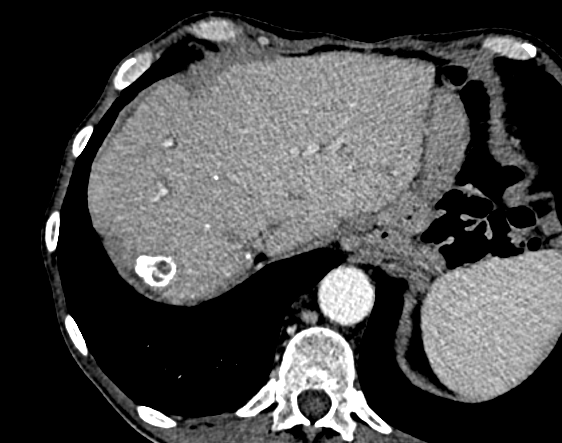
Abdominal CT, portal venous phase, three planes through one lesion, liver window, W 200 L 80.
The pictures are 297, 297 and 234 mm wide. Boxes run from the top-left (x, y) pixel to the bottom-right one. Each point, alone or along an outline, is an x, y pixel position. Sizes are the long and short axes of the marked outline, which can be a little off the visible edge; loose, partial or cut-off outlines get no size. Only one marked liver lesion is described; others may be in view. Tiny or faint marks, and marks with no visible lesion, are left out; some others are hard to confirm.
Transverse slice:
This slice shows a hyperattenuating lesion in the right lobe, about 21 by 17 mm. It is hyperattenuating to the liver parenchyma by about 90 HU (175 versus 85 HU). It contains markedly hyperattenuating material (over 500 HU) at (141, 268). Position: (134, 254) to (172, 286).
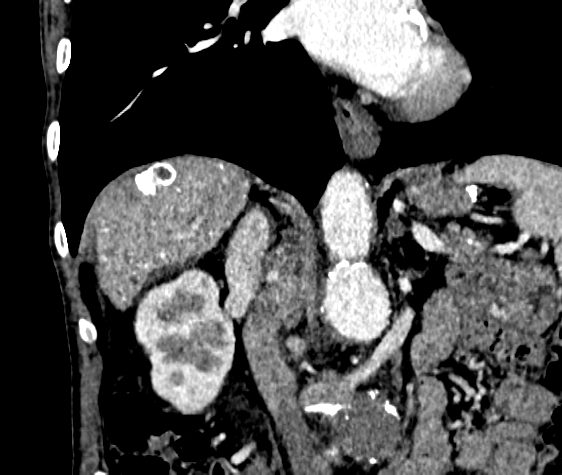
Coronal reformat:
22 by 17 mm. Its bounding box is (134, 163) to (172, 196).
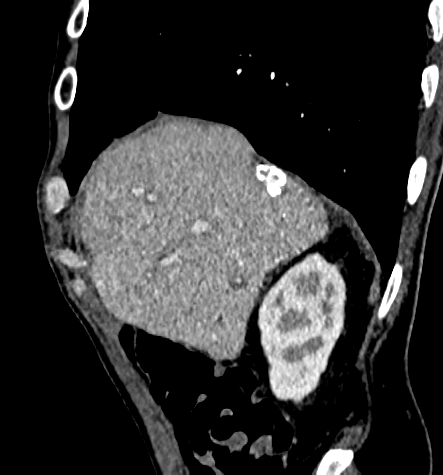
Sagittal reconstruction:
20 by 16 mm. Its bounding box is (255, 163) to (286, 196).
Impression: The lesion is 2.1 x 1.7 x 1.8 cm in extent (transverse x anteroposterior x craniocaudal), about 3.4 mL.